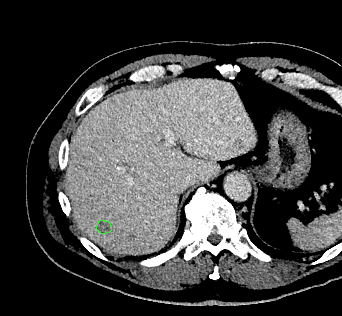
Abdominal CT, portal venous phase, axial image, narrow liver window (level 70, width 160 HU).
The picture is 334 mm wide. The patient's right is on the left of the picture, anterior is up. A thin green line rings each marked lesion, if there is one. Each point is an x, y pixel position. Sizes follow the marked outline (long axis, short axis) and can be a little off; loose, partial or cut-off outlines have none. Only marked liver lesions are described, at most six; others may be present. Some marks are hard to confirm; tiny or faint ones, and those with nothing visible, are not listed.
FINDINGS: A round hypoattenuating lesion is seen in the right hepatic lobe; it measures about 1.4 x 1.2 cm on this slice. It measures about 60 HU against about 80 HU in the liver around it.
Conclusion: Round hypoattenuating lesion in the right hepatic lobe, 1.4 cm on this slice.